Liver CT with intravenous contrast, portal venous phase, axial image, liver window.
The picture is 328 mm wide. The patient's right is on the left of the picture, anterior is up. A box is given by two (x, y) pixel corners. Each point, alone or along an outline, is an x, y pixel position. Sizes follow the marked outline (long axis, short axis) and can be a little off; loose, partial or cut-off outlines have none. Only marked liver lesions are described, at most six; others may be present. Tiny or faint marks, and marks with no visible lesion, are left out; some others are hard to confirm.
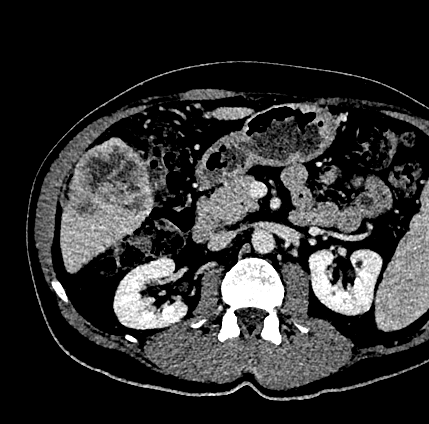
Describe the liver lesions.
This slice shows a large hypoattenuating lesion in the right liver lobe. It is larger on the slices above.
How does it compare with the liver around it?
It is hypoattenuating to the liver parenchyma by about 30 HU (55 versus 85 HU). It enhances only in part, measuring from about 20 to 85 HU. It may consist of adjoining lesions.
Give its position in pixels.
Position: (113, 175).